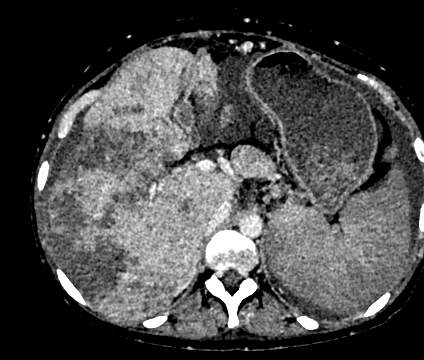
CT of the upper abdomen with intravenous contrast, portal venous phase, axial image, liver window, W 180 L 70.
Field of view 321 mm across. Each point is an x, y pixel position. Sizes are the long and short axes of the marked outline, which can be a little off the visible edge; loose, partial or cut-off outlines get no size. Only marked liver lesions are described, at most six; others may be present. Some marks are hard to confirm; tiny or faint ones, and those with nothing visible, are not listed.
One marked liver lesion appears as at least four separate parts on this slice. (1a) Large hypoattenuating part, in the right hepatic lobe, at (80, 236). (1b) Mildly hypoattenuating part, in the right lobe, toward the back, at (160, 290). (1c) 22 x 9 mm hypoattenuating, poorly enhancing part in the liver, at (133, 109). (1d) 10 x 8 mm hypoattenuating, poorly enhancing part in the liver, at (184, 205). Part 1a measures about 50 HU against about 95 HU in the liver around it. It enhances only in part, measuring from about 25 to 90 HU. It may consist of adjoining lesions.